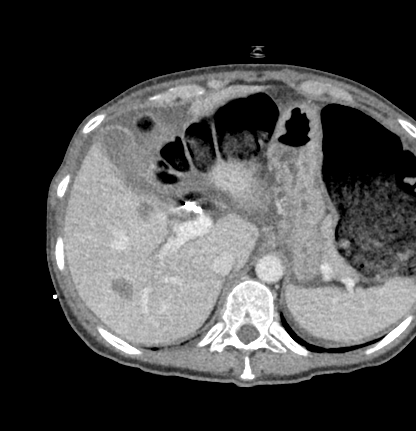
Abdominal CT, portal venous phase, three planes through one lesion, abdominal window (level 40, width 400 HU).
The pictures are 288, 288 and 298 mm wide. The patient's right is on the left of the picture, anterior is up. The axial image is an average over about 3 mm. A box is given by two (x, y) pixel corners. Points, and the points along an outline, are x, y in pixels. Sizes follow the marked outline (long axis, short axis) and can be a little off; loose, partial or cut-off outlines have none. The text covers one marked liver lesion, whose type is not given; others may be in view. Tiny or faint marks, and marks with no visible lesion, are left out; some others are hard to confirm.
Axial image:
This slice shows an oval poorly enhancing, hypoattenuating lesion in the right hepatic lobe, posteriorly, about 1.7 x 1.2 cm. Its attenuation is about 60 HU; the adjacent liver is about 125 HU. It lies within (112, 278)-(132, 299).
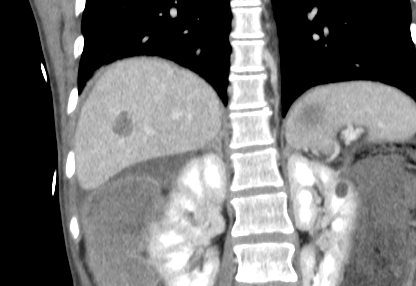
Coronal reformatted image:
1.8 x 1.4 cm. Its bounding box is (112, 111)-(132, 135).
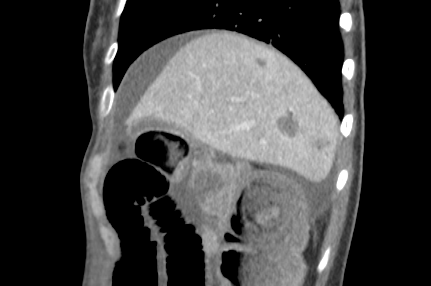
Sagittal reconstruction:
1.8 x 1.4 cm. It lies within (277, 111)-(298, 136).
Summary: The lesion spans 15 mm transverse, 17 mm anteroposterior and 18 mm craniocaudal, volume about 1.8 mL.